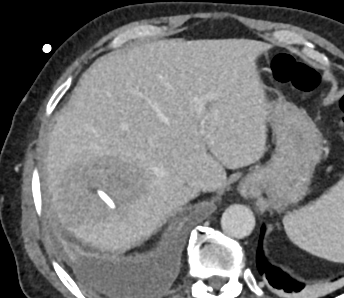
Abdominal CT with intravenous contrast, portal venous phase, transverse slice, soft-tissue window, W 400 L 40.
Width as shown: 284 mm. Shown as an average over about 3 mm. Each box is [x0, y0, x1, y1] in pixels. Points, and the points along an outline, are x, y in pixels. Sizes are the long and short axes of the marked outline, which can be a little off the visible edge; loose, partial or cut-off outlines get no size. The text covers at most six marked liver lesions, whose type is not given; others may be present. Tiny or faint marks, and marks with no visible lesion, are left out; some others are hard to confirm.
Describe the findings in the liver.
Ovoid hypoattenuating lesion in the right lobe, about 85 by 56 mm.
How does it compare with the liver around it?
Its attenuation is about 70 HU; the adjacent liver is about 105 HU. It contains markedly hyperattenuating material (over 500 HU) at (102, 194).
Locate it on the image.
Its bounding box is [52, 155, 149, 228].